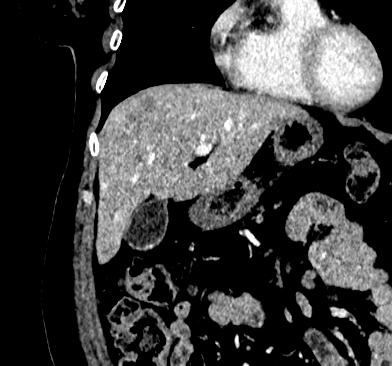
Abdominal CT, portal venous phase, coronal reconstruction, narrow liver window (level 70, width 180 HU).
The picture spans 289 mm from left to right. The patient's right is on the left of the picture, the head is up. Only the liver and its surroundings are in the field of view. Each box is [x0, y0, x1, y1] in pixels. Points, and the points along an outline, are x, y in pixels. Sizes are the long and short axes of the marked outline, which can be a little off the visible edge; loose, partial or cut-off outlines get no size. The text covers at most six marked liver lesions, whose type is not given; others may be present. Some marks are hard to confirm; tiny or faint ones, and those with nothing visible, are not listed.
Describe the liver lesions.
Hypoattenuating lesion in the right hepatic lobe, about 1.1 x 1.0 cm.
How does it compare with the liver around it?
It measures about 65 HU against about 90 HU in the liver around it.
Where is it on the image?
Its bounding box is [142, 96, 155, 110].